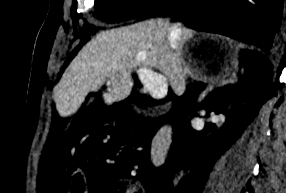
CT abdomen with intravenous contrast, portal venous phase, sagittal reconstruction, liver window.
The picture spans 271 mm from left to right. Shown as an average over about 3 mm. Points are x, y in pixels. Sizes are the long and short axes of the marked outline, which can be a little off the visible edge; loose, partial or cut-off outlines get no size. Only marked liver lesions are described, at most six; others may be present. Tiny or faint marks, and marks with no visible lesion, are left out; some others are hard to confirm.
Description: Rounded hypoattenuating focal lesion mainly in the right lobe, about 56 x 47 mm. It measures about 20 HU against about 95 HU in the liver around it. Its attenuation is heterogeneous.
Impression: Rounded hypoattenuating focal lesion mainly in the right lobe, up to 5.6 cm here.